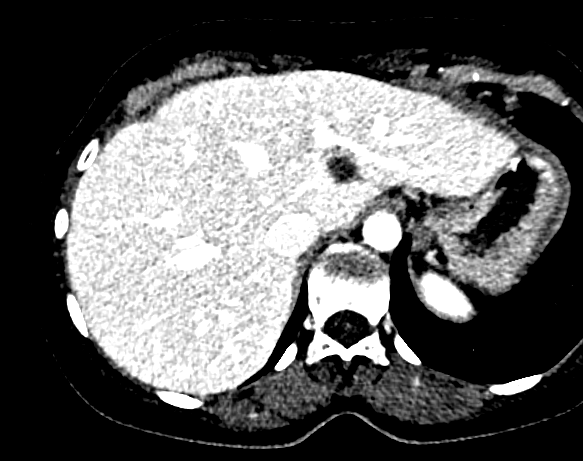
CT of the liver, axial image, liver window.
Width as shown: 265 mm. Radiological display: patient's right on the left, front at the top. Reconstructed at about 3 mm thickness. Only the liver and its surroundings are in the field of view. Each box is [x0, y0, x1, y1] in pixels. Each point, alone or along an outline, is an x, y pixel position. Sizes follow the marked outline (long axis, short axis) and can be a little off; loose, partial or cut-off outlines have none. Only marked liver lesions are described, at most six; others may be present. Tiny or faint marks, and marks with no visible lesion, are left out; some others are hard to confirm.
{"findings": "Hypoattenuating lesion in the liver, about 1.5 x 1.3 cm.", "appearance": "It is hypoattenuating to the liver parenchyma by about 150 HU (55 versus 205 HU).", "position": "Its edge follows 338,155 348,155 352,158 357,168 356,177 343,182 333,178 329,172 328,163.", "impression": "Hypoattenuating lesion, 1.5 cm, in the liver."}